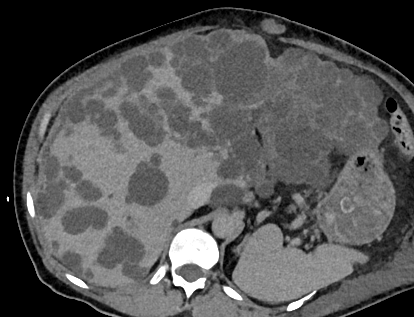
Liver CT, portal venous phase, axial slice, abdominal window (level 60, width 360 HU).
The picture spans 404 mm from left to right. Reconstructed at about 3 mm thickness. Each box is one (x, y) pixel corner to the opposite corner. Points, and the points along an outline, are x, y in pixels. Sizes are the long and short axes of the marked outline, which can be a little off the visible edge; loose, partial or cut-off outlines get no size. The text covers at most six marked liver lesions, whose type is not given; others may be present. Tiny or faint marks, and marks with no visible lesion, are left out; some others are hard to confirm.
FINDINGS: There are at least 13 marked areas on this slice; they are parts of at least two liver lesions. (1a) Hypoattenuating part mostly in the left hepatic lobe, subcapsular, 314 by 138 mm overall, within (64, 34) to (384, 186). (1b) Hypoattenuating part, 56 by 47 mm, in the right liver lobe, toward the back, within (95, 226) to (145, 277). (1c) Hypoattenuating part, 56 by 38 mm, in the liver, within (126, 155) to (167, 205). (1d) 55 by 37 mm hypoattenuating part in the liver, within (120, 95) to (163, 146). (1e) Lobulated hypoattenuating part, 63 by 26 mm overall, in the right lobe, within (35, 157) to (66, 219). (1f) 45 by 25 mm oval hypoattenuating part in the right liver lobe, posteriorly, within (62, 205) to (107, 233). Part 1a's attenuation is about 15 HU; the adjacent liver is about 70 HU. It could be a cluster of lesions or two adjacent lesions that have merged.
Summary: Multiple liver lesions in both lobes, up to 31.4 cm here. All are hypoattenuating to the liver.